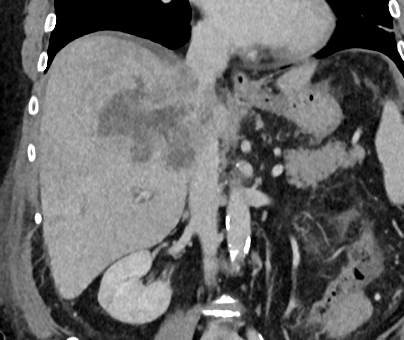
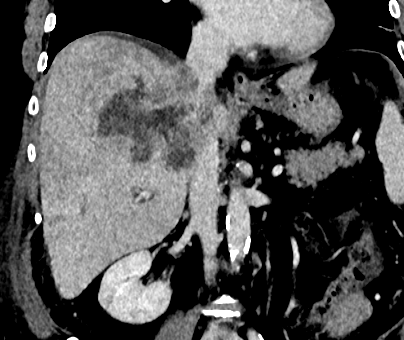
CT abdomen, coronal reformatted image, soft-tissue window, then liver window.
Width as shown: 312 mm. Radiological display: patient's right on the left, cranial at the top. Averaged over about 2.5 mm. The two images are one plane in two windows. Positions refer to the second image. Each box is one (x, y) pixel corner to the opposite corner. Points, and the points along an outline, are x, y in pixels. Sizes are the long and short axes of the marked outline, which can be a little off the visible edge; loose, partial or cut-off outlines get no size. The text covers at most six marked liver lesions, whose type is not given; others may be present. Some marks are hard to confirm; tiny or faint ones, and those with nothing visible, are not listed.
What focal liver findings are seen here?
There is a large lobulated hypoattenuating mass lesion mostly in the right hepatic lobe.
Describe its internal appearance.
Its attenuation is about 50 HU; the adjacent liver is about 90 HU. It is heterogeneous, ranging from about 20 to 80 HU. It could be a cluster of lesions or two adjacent lesions that have merged.
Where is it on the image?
It lies at (137, 121).